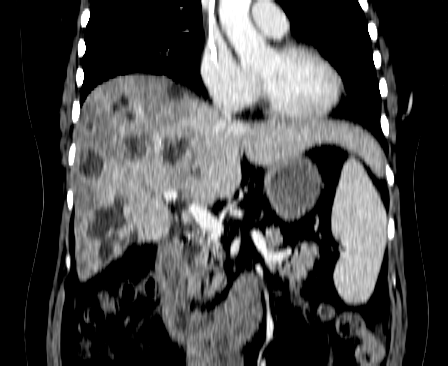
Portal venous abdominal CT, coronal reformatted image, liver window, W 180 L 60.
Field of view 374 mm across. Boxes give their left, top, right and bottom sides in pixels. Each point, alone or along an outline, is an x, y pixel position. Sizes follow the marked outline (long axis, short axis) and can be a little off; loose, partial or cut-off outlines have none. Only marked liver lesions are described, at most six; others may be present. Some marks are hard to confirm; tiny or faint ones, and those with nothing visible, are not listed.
This plane shows seven marked areas, which belong to five liver lesions. (1) Large hypoattenuating lesion, in the right lobe, at (108, 232). (2a) Large hypoattenuating part in the right lobe, at (137, 145). (3) Hypoattenuating lesion, 2.9 x 2.3 cm, in the liver, within left=162, top=135, right=189, bottom=167. (2b) Hypoattenuating part, 2.8 x 2.3 cm, in the right liver lobe, within left=77, top=147, right=104, bottom=179. (2c) 2.2 x 1.5 cm hypoattenuating part in the right liver lobe, outline (120, 96) (126, 96) (126, 98) (128, 99) (128, 107) (126, 108) (126, 110) (130, 111) (130, 113) (132, 114) (132, 119) (127, 119) (125, 110) (116, 110) (115, 113) (112, 110) (114, 102) (117, 102). (4) 1.6 x 1.4 cm rounded hypoattenuating lesion in the liver, abutting the liver capsule, within left=167, top=84, right=183, bottom=101. Lesion 1's attenuation is about 30 HU; the adjacent liver is about 75 HU. It enhances only in part, measuring from about 5 to 75 HU. It may consist of adjoining lesions.